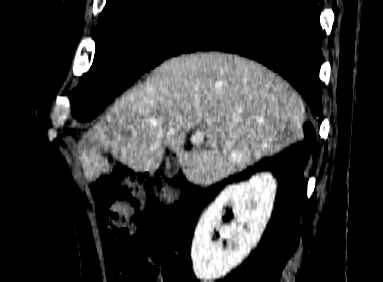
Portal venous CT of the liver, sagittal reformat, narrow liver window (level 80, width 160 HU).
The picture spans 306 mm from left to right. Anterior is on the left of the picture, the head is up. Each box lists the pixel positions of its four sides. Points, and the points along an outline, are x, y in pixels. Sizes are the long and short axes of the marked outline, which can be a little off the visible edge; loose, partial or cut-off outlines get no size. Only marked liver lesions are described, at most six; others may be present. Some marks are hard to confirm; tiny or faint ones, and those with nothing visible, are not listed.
Findings: A faintly hypoattenuating focal lesion is seen in the right lobe, posteriorly. Its attenuation is about 70 HU; the adjacent liver is about 85 HU. It lies at (281, 139).
Conclusion: Faintly hypoattenuating focal lesion in the right lobe.